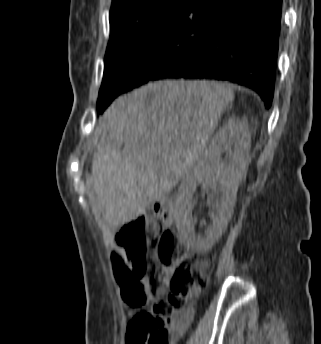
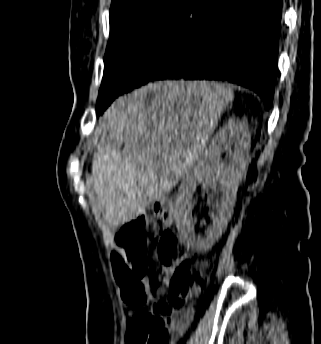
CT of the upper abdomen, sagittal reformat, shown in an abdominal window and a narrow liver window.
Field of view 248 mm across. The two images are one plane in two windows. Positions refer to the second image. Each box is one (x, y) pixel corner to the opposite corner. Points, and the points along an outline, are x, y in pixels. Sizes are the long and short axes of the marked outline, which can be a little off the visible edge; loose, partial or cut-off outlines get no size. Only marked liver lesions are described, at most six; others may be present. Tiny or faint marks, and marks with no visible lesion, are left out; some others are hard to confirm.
Findings: A large lesion is seen in the right lobe. Location on the image: (169, 127).
Impression: Large lesion in the right lobe.